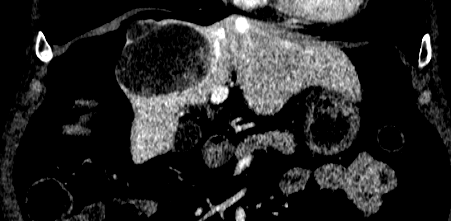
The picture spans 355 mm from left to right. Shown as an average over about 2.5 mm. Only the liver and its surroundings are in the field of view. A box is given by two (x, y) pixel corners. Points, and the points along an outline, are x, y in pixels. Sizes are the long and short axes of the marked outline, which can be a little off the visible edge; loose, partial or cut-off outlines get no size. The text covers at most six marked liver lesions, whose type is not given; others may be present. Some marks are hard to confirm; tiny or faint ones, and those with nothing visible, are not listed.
Portal venous abdominal CT, coronal reformatted image, liver window, W 160 L 110.
On this image: A hypoattenuating mass lesion is seen in the liver, subcapsular; it measures about 7.7 x 6.1 cm on this plane. It is hypoattenuating to the liver parenchyma by about 95 HU (40 versus 135 HU). It enhances only in part. Its bounding box is (117, 22)-(211, 97).
Summary: Hypoattenuating mass lesion, 7.7 cm, in the liver.